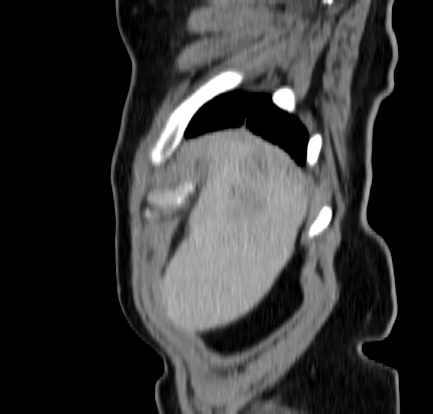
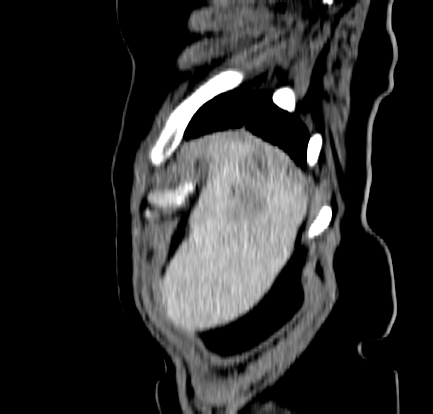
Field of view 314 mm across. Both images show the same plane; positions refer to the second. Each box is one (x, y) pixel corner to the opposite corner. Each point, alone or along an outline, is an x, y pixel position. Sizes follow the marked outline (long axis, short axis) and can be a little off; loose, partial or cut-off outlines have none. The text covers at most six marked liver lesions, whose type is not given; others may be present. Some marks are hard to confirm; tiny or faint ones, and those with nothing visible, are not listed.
Abdominal CT, sagittal reformat, shown in an abdominal window and a narrow liver window.
Lobulated hypoattenuating lesion in the right hepatic lobe, about 55 by 28 mm overall. It measures about 75 HU against about 95 HU in the liver around it. It may consist of adjoining lesions. Location on the image: (227, 152) to (266, 223).